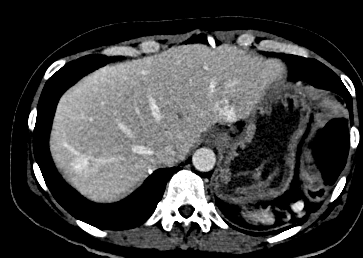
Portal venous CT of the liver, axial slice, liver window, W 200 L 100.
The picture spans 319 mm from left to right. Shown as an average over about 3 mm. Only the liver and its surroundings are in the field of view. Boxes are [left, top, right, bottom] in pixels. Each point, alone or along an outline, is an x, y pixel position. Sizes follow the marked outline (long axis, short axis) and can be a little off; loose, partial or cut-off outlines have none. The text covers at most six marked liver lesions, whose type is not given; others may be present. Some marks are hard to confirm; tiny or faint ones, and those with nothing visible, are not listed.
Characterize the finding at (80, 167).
Rounded hyperattenuating focal lesion in the right liver lobe, about 18 by 16 mm. It is hyperattenuating to the liver parenchyma by about 30 HU (155 versus 125 HU).
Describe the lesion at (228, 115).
Hyperattenuating lesion in the left liver lobe.